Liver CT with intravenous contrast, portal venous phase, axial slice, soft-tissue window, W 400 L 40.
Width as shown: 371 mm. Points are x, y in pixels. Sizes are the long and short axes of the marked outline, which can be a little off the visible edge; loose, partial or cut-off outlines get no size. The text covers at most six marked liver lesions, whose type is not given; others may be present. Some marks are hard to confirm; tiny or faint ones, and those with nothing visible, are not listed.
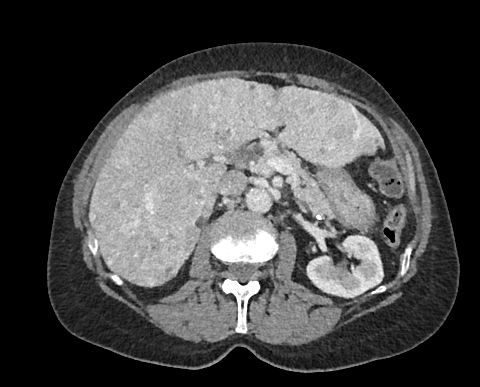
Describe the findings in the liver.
This slice shows at least nine marked areas, which belong to at least seven liver lesions. (1a) Hypoattenuating part, in the liver, at (190, 235). (1b) Hypoattenuating part in the right liver lobe, toward the back, at (155, 247). (2) Hypoattenuating lesion in the left liver lobe, at (221, 136). (3) 1.2 x 1.0 cm round hypoattenuating lesion in the left liver lobe, at (339, 133). (4) Hypoattenuating focal lesion, in the liver, at (192, 187). (5) Hypoattenuating lesion, 0.6 cm, in the left hepatic lobe, at (333, 105). Lesion 5 is too small to characterize.
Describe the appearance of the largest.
Part 1a is hypoattenuating to the liver parenchyma by about 25 HU (95 versus 120 HU). Its outline is notched, as when neighboring lesions touch.